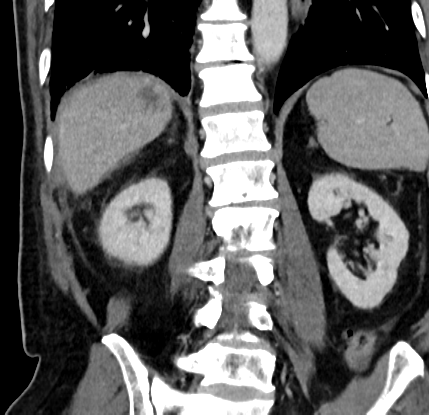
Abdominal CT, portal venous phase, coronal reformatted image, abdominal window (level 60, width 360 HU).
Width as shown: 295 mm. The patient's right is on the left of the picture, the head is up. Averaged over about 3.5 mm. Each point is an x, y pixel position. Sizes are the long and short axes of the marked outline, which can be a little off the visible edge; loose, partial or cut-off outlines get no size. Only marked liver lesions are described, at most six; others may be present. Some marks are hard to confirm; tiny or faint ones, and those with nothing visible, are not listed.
On this image: A hypoattenuating, poorly enhancing lesion is seen in the right hepatic lobe; it measures about 20 x 17 mm on this plane. Its attenuation is about 35 HU; the adjacent liver is about 80 HU.
Conclusion: Hypoattenuating, poorly enhancing lesion in the right hepatic lobe, up to 2.0 cm here.